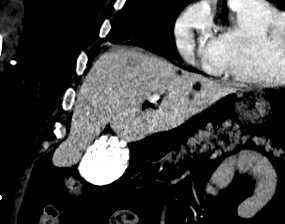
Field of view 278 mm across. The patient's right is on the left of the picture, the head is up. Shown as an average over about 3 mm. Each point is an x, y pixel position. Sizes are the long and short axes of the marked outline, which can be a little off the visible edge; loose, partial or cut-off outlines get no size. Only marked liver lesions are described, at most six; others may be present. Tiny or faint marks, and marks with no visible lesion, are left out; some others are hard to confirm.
CT of the liver, coronal reconstruction, narrow liver window (level 100, width 160 HU).
There are three marked areas on this plane; they are parts of two liver lesions. (1a) Hypoattenuating part, 1.0 x 0.8 cm, in the left lobe, at (196, 86). (2) 0.6 cm hypoattenuating lesion in the liver, at (178, 72). (1b) 0.6 cm hypoattenuating part in the left liver lobe, at (191, 95). At this size, lesion 2 is too small to characterize. Part 1a measures about 20 HU against about 115 HU in the liver around it. Its margin is well defined.